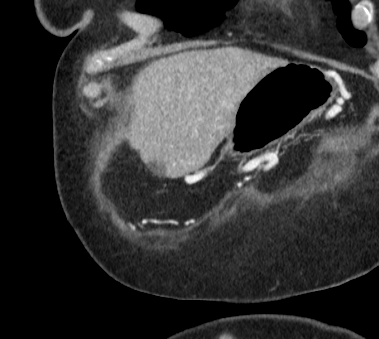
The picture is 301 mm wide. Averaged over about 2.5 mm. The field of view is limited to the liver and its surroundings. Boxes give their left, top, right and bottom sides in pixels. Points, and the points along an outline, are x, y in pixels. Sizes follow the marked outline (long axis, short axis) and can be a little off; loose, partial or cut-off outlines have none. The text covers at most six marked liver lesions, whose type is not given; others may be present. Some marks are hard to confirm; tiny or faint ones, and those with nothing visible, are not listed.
CT of the liver, portal venous phase, coronal reformat, soft-tissue window, W 400 L 40.
There is a hypoattenuating focal lesion in the liver. It lies at (154, 164).